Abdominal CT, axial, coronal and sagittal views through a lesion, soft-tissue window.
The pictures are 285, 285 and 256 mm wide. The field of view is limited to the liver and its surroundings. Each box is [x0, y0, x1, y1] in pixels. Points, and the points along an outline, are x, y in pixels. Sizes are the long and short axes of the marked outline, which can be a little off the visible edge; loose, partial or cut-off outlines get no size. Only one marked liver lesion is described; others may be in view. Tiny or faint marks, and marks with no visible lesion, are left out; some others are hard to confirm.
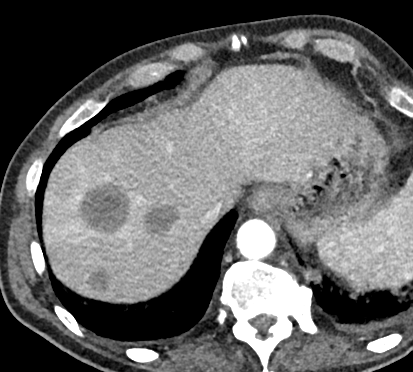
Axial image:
A hypoattenuating lesion is seen in the right lobe, toward the back; it measures about 1.7 x 1.5 cm on this slice. It measures about 45 HU against about 100 HU in the liver around it. Location on the image: [88, 268, 109, 292].
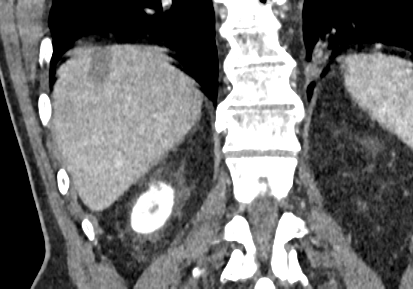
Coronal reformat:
2.6 x 1.5 cm. Location on the image: [88, 48, 111, 83].
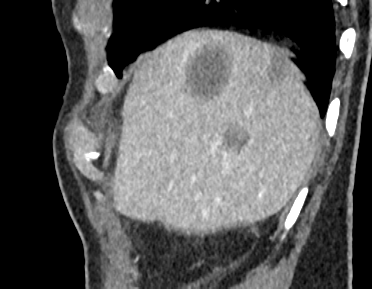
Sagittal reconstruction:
2.5 x 1.6 cm. Location on the image: [268, 48, 291, 83].
Impression: The lesion is 1.7 x 1.8 x 2.5 cm in extent (transverse x anteroposterior x craniocaudal), about 3.5 mL.